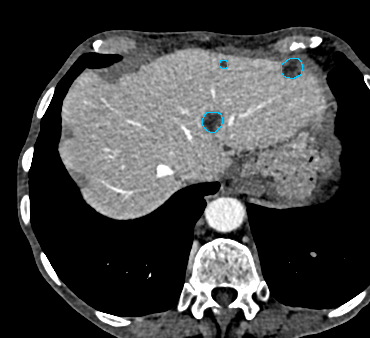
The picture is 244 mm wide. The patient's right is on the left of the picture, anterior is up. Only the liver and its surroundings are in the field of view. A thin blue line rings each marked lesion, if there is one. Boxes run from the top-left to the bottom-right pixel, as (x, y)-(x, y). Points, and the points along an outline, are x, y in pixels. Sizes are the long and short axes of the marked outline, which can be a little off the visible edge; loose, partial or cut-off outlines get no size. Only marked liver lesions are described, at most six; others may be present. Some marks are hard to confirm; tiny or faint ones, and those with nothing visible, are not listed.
CT of the upper abdomen with intravenous contrast, portal venous phase, axial image, liver window, W 200 L 100.
Three marked liver lesions are seen on this slice. (1) Round hypoattenuating focal lesion, 1.4 x 1.2 cm, in the left lobe, at (292, 68). (2) Rounded hypoattenuating lesion, 1.3 x 1.2 cm, in the left liver lobe, at (212, 121). (3) 0.5 cm hypoattenuating focal lesion in the left liver lobe, at (223, 64). Lesion 3 is too small to characterize. Lesion 1 is hypoattenuating to the liver parenchyma by about 80 HU (40 versus 120 HU).